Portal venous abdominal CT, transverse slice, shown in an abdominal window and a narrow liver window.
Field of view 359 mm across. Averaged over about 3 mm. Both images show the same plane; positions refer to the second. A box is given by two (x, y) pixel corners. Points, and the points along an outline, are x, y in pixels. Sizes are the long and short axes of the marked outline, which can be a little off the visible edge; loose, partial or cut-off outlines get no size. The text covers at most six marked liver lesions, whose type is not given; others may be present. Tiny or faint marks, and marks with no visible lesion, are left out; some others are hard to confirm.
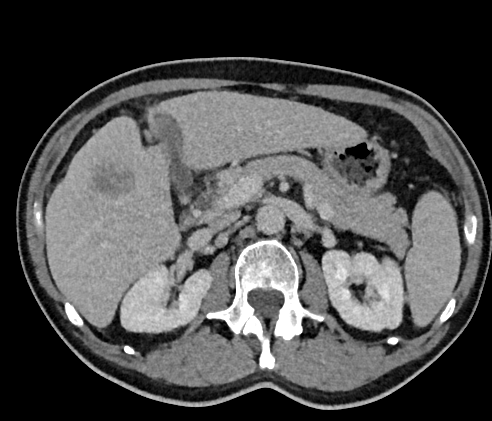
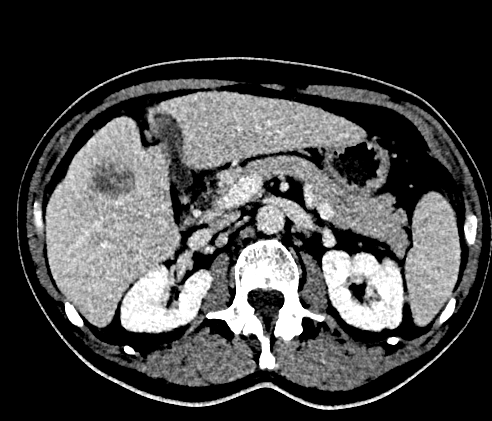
This slice shows an oval hypoattenuating, poorly enhancing mass in the right hepatic lobe. It is larger on the slices above. Its attenuation is about 55 HU; the adjacent liver is about 95 HU. Position: (108, 179).